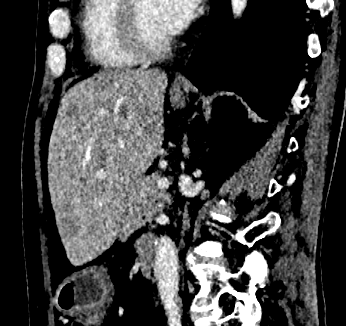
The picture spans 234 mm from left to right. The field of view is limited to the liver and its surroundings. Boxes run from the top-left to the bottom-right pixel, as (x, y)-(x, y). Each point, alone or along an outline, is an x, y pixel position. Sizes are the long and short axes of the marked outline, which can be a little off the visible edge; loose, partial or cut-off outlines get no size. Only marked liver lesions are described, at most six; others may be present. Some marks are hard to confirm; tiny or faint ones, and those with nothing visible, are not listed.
CT of the upper abdomen, portal venous phase, sagittal reconstruction, narrow liver window (level 80, width 150 HU).
FINDINGS: This plane shows at least two marked liver lesions. (1) Hypoattenuating lesion, 15 by 12 mm, in the left lobe, outline (65, 217) (75, 218) (77, 224) (75, 234) (70, 235) (69, 237) (65, 237) (63, 235) (61, 220). (2) Hypoattenuating focal lesion, in the left hepatic lobe, at (123, 111). This plane passes near its edge. Lesion 1 is hypoattenuating to the liver parenchyma by about 20 HU (75 versus 95 HU).
Summary: Multiple liver lesions in the left lobe, up to 1.5 cm here.